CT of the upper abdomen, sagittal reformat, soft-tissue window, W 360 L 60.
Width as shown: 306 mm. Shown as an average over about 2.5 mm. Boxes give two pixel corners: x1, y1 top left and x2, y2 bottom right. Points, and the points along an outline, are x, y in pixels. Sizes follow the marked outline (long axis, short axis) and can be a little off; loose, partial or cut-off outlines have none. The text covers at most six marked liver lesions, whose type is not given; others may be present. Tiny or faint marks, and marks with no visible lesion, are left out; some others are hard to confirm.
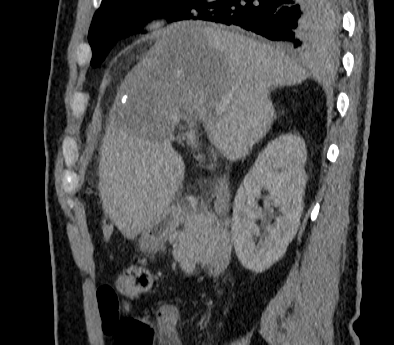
FINDINGS: Hypoattenuating lesion mostly in the right hepatic lobe, about 101 x 67 mm. It measures about 45 HU against about 65 HU in the liver around it. A markedly hyperattenuating focus of over 300 HU lies within it at (124, 98). Its edge follows 177,26 197,28 211,45 224,53 228,66 228,85 226,92 218,101 198,108 191,115 178,115 175,118 172,132 164,141 149,141 117,125 113,112 121,98 127,78 146,61 166,33.
IMPRESSION: Hypoattenuating lesion mostly in the right hepatic lobe, 10.1 cm on this plane.